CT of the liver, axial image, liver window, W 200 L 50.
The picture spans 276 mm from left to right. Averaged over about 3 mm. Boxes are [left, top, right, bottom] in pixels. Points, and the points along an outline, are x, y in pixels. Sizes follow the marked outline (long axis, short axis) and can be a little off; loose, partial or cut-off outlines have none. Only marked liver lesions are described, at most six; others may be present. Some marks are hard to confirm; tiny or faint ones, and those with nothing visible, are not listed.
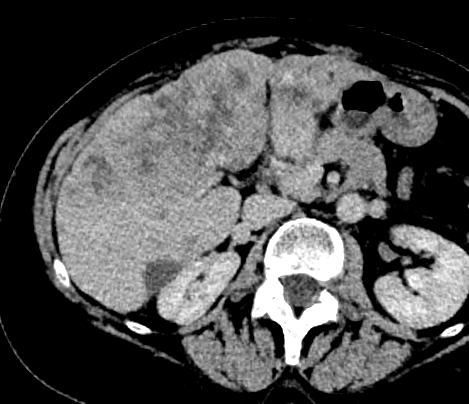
Description: This slice shows at least three marked areas, which belong to at least two liver lesions. (1a) Large hypoattenuating part, mainly in the right lobe, at (214, 110). (1b) Heterogeneous part, in the left liver lobe, subcapsular, at (297, 89). (2) 5 mm hypoattenuating lesion in the right lobe, within [158, 210, 165, 218]. Lesion 2 is too small to characterize. Part 1a measures about 55 HU against about 75 HU in the liver around it.
Summary: Multiple liver lesions in both lobes.